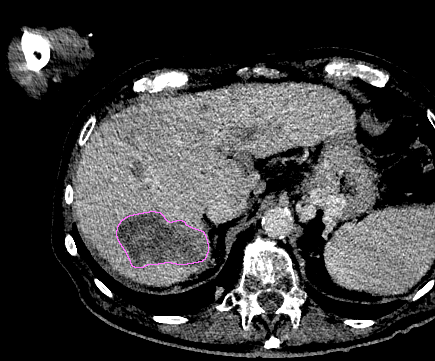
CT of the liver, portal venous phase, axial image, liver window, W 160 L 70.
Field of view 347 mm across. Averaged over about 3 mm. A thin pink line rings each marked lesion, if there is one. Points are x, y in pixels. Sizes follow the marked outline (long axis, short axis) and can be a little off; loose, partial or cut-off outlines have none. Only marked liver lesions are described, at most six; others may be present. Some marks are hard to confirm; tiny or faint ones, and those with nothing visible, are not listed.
On this image: A poorly enhancing, hypoattenuating lesion is seen in the right hepatic lobe; it measures about 7.4 x 4.5 cm on this slice. Its attenuation is about 45 HU; the adjacent liver is about 85 HU.
Impression: Poorly enhancing, hypoattenuating lesion, 7.4 cm, in the right hepatic lobe.